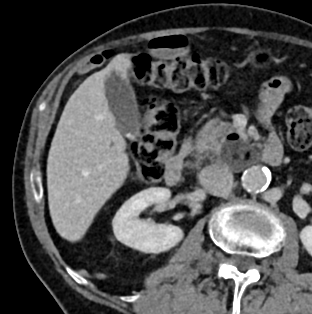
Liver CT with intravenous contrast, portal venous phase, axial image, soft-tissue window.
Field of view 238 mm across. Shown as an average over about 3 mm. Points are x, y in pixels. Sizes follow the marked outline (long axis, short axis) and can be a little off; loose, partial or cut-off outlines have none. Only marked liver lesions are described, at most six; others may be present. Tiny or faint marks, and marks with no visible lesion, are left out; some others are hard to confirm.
{"findings": "Hypoattenuating lesion in the right liver lobe, about 6 mm. It is too small to characterize.", "position": "It lies at (112, 143).", "impression": "Hypoattenuating lesion, 6 mm, in the right liver lobe."}